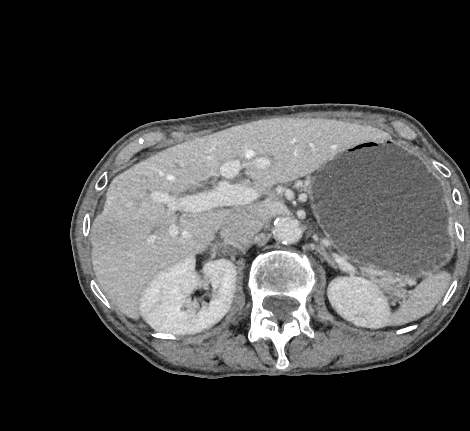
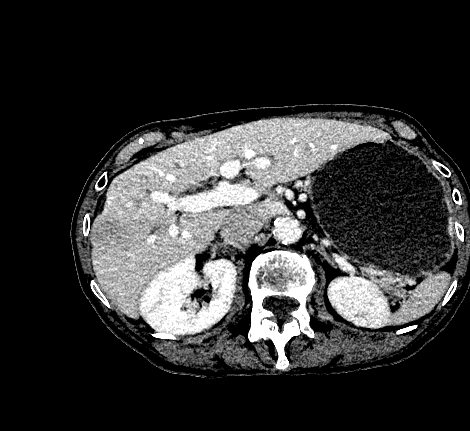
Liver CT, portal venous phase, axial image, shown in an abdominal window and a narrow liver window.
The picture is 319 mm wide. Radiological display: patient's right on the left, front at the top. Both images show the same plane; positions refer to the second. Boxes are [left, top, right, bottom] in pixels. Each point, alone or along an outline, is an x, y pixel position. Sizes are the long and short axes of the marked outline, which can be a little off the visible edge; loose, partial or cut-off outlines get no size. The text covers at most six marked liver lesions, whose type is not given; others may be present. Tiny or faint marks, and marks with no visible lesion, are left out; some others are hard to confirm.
On this image: A faintly hypoattenuating lesion is seen in the right hepatic lobe. This slice passes near its upper end. It measures about 90 HU against about 105 HU in the liver around it. It lies at (108, 230).
Impression: Faintly hypoattenuating lesion in the right hepatic lobe.